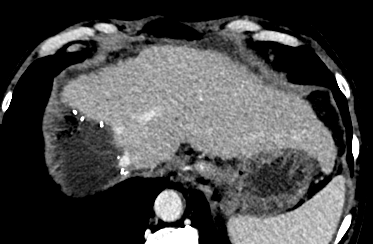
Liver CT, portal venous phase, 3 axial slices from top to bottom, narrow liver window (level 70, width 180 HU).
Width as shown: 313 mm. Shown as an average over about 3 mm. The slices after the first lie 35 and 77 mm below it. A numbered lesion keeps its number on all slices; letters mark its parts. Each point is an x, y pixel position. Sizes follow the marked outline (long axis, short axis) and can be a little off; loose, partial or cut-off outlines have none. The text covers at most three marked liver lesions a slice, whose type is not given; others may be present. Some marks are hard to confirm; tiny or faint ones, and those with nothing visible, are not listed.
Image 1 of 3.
No liver lesion is outlined on this slice. The liver measures about 90 HU.
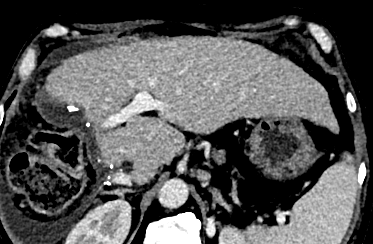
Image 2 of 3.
(1) Hypoattenuating focal lesion in the liver, about 11 x 11 mm. Its attenuation is about 10 HU; the adjacent liver is about 90 HU. It is well defined. Position: (127, 166).
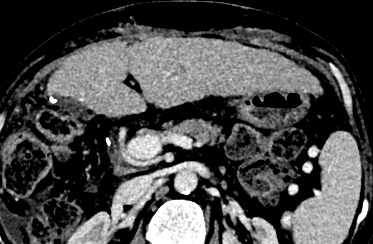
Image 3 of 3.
No focal liver lesion is marked on this slice. Liver attenuation is about 90 HU.
Summary: One liver lesion is marked in the scan. It is 1.1 x 1.2 x 1.2 cm in extent (transverse x anteroposterior x craniocaudal), about 0.74 mL.